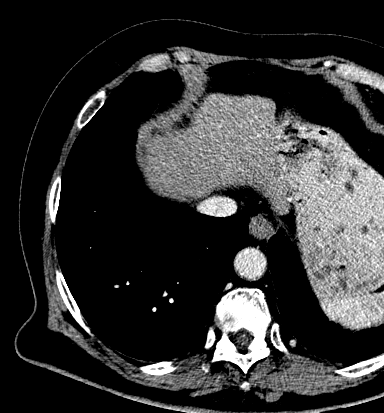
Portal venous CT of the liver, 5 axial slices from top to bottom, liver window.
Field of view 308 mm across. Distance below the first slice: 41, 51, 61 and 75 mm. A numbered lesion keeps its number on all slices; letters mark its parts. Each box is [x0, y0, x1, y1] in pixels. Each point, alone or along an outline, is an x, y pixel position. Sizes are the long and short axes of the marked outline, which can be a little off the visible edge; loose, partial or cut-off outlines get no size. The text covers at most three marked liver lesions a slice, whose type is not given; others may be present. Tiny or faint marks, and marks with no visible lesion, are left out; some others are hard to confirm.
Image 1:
No liver lesion is outlined on this slice.
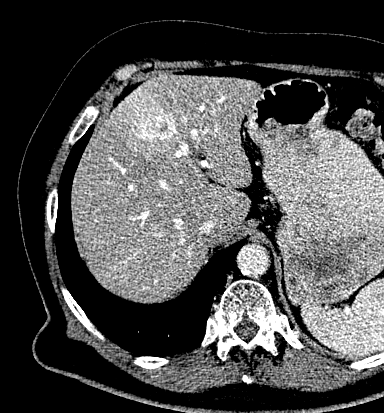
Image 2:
(1) Heterogeneously enhancing lesion in the liver. This slice passes near its upper end. Its values run from about 75 to 150 HU. Position: (152, 129).
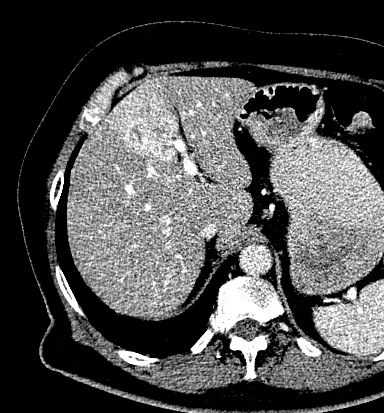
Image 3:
(1) This slice shows a faintly hyperattenuating mass in the liver. Its attenuation is about 110 HU; the adjacent liver is about 95 HU. It lies at (148, 135).
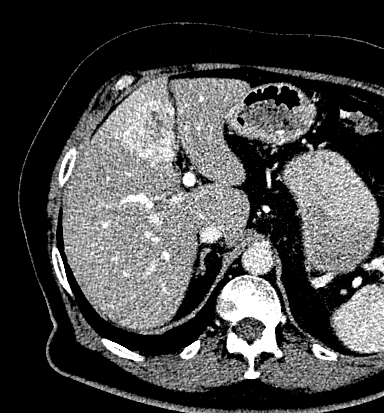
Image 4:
(1) A lesion with heterogeneous enhancement is seen in the liver; it measures about 4.6 x 4.0 cm on this slice. Its values run from about 65 to 145 HU. Location on the image: [124, 105, 173, 157].
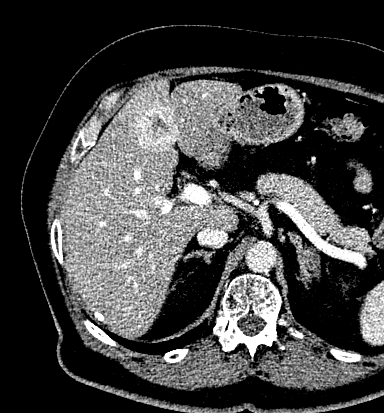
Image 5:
(1) There is a rounded lesion with heterogeneous enhancement in the liver, measuring about 3.3 x 3.0 cm. Its values run from about 60 to 145 HU. Its bounding box is [138, 107, 172, 145].
IMPRESSION: The scan holds one marked liver lesion.